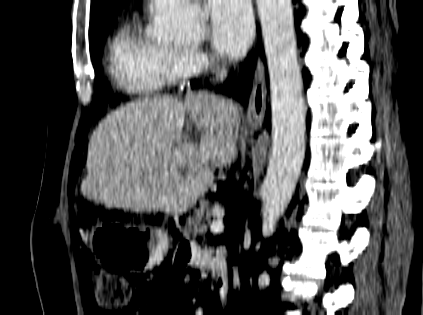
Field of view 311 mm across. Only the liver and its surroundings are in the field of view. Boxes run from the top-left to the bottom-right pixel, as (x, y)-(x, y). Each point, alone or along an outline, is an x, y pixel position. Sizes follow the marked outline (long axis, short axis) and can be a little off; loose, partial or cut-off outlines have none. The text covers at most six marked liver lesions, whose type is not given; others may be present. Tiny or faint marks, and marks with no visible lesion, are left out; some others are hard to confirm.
Liver CT, portal venous phase, sagittal reconstruction, narrow liver window (level 90, width 200 HU).
FINDINGS: Two marked liver lesions are seen on this plane. (1) 1.7 x 1.3 cm oval poorly enhancing, hypoattenuating lesion in the left liver lobe, within (183, 123)-(200, 142). (2) 0.9 cm hypoattenuating lesion in the left hepatic lobe, within (178, 167)-(188, 175). At this size, lesion 2 is too small to characterize. Lesion 1's attenuation is about 45 HU; the adjacent liver is about 105 HU.
Summary: Two liver lesions in the left lobe, the largest 1.7 cm on this plane.